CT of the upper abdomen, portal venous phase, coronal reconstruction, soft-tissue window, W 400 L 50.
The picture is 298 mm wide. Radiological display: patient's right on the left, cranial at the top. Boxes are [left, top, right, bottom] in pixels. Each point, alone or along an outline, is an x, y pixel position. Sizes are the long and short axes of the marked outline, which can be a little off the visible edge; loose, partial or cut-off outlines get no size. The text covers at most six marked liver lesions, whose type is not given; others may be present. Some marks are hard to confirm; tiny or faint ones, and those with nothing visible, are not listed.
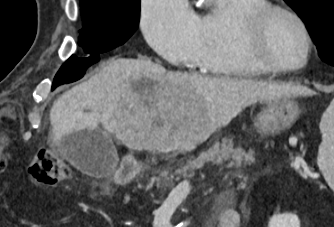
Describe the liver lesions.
Hypoattenuating lesion in the liver, about 8.8 x 7.1 cm.
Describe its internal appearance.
It measures about 75 HU against about 100 HU in the liver around it. It is partially enhancing, ranging from about 35 to 95 HU.
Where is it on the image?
Position: [113, 73, 210, 151].